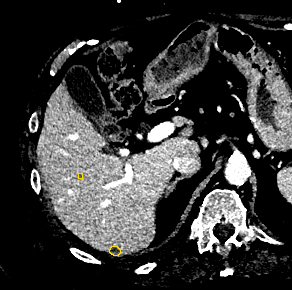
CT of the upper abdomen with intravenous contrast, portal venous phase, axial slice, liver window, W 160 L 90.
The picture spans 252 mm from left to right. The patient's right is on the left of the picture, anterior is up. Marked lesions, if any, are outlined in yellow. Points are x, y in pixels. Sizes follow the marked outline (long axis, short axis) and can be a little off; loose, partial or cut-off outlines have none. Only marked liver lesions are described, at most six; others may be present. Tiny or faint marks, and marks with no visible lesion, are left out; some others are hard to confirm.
Findings: Two focal liver lesions are marked on this slice. (1) 8 mm hypoattenuating lesion in the right liver lobe, posteriorly, at (114, 250). (2) Hypoattenuating lesion, 4 mm, in the right liver lobe, at (80, 175). At this size, both are too small to characterize.
Conclusion: Multiple liver lesions in the right lobe, up to 8 mm here.